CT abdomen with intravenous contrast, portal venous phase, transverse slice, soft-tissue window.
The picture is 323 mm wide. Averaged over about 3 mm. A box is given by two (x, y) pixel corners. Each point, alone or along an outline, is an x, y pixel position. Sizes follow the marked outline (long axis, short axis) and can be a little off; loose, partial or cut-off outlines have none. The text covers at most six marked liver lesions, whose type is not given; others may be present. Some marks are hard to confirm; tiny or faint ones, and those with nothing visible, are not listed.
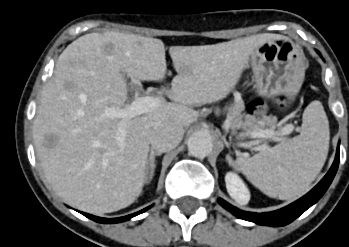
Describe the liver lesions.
This slice shows at least four marked liver lesions. (1) Hypoattenuating lesion, 18 by 16 mm, in the right liver lobe, within (42, 133)-(59, 149). (2) 15 by 12 mm hypoattenuating lesion in the left liver lobe, within (177, 62)-(191, 74). (3) 13 by 12 mm hypoattenuating focal lesion in the liver, within (101, 42)-(113, 55). (4) Round hypoattenuating lesion, 11 by 10 mm, in the right hepatic lobe, anteriorly, within (64, 81)-(75, 90).
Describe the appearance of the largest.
Lesion 1 is hypoattenuating to the liver parenchyma by about 35 HU (75 versus 110 HU).